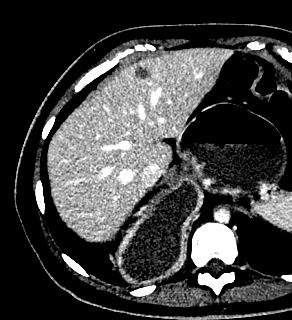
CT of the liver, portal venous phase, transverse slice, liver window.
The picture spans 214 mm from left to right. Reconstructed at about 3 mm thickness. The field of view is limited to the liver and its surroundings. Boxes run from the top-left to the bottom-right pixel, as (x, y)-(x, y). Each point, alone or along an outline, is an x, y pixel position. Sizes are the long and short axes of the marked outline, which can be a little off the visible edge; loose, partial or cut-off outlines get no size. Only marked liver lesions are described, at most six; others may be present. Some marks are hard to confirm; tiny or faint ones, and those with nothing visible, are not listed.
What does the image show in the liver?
This slice shows a rounded poorly enhancing, hypoattenuating focal lesion in the liver, about 10 x 9 mm.
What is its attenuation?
Its attenuation is about 60 HU; the adjacent liver is about 120 HU. It is well circumscribed.
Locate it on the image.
It lies within (135, 67)-(148, 78).